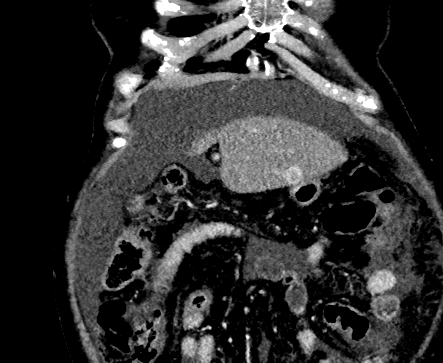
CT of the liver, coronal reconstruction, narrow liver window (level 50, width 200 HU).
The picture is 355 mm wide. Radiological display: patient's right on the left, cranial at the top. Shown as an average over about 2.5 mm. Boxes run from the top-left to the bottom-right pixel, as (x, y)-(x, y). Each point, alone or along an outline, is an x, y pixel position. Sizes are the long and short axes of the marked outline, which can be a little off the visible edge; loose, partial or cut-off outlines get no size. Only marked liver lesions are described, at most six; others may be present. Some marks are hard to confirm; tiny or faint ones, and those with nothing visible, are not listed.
FINDINGS: A rounded hyperattenuating lesion is seen in the left lobe; it measures about 15 x 14 mm on this plane. It measures about 90 HU against about 55 HU in the liver around it. It lies within (284, 166)-(301, 183).
IMPRESSION: Rounded hyperattenuating lesion in the left lobe, 1.5 cm on this plane.